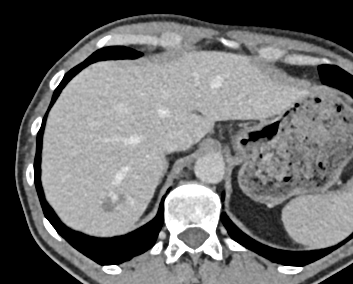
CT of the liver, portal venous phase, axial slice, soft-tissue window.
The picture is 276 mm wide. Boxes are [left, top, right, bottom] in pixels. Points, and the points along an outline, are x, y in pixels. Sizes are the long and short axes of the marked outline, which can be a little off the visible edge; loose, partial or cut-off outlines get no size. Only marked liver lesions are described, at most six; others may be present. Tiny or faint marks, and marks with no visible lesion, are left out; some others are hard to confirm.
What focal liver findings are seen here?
An ovoid hypoattenuating focal lesion is seen in the right lobe, posteriorly; it measures about 20 x 13 mm on this slice.
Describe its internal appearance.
It measures about 65 HU against about 115 HU in the liver around it.
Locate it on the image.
Its edge follows 119,194 124,196 124,201 112,211 103,210 101,207 103,199 107,196 114,197.